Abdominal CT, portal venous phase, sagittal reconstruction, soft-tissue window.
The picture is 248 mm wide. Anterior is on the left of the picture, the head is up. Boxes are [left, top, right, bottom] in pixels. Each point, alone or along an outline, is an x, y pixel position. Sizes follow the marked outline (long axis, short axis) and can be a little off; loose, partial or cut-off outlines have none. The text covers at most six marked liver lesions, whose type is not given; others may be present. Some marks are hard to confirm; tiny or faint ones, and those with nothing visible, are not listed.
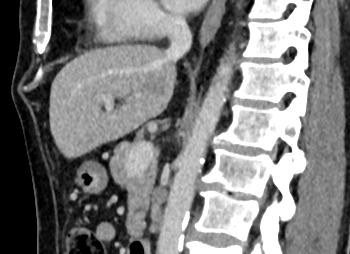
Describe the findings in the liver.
Rounded hypoattenuating lesion in the liver, about 17 by 16 mm.
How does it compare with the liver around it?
It measures about 75 HU against about 105 HU in the liver around it.
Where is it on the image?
It lies within [145, 75, 166, 95].